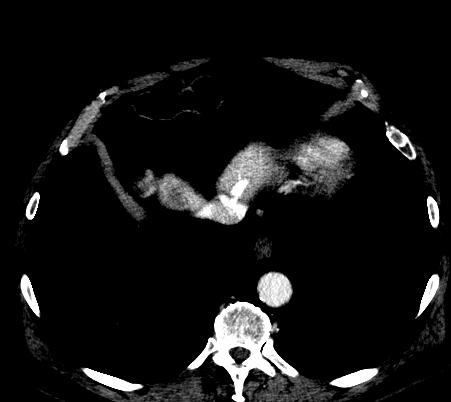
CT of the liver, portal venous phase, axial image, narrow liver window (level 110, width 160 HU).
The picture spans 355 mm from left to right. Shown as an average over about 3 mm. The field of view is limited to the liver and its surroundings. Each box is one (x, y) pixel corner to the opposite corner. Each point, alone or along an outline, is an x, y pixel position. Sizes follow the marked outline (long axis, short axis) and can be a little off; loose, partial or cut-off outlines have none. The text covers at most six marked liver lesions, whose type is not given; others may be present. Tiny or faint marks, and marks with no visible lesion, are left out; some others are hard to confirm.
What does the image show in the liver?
This slice shows two marked areas that join into one lesion outside it. (1a) Part, in the liver, at (143, 187). This slice passes near its upper end. (1b) Hypoattenuating part, in the liver, at (174, 193). This slice passes near its upper end.